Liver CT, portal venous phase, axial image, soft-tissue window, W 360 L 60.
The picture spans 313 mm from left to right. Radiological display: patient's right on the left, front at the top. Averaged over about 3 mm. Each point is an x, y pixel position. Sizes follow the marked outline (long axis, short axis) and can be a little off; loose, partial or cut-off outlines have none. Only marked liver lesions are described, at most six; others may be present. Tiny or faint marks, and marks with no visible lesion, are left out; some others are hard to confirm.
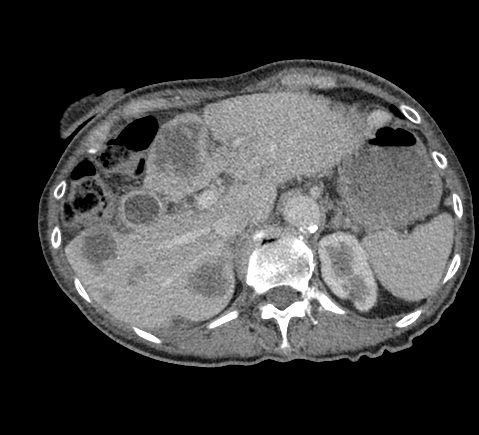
At least five marked liver lesions are seen on this slice. (1) Hypoattenuating, poorly enhancing lesion, 4.1 x 3.8 cm, mainly in the right lobe, at (177, 153). (2) Hypoattenuating lesion, 2.9 x 2.3 cm, in the right liver lobe, at (98, 246). (3) 2.7 x 2.2 cm poorly enhancing, hypoattenuating focal lesion mostly in the right hepatic lobe, at (210, 279). (4) Oval hypoattenuating lesion, in the right lobe, posteriorly, at (137, 274). It is larger on the slices above. (5) Hypoattenuating focal lesion in the right lobe, toward the back, at (107, 297). This slice passes near its lower end. Lesion 1 measures about 45 HU against about 95 HU in the liver around it.